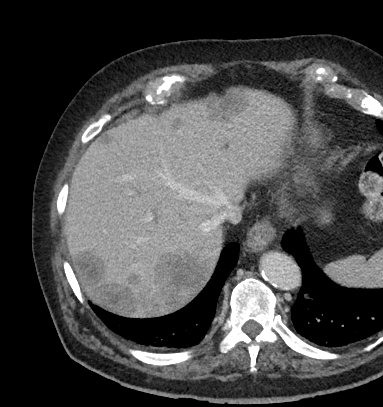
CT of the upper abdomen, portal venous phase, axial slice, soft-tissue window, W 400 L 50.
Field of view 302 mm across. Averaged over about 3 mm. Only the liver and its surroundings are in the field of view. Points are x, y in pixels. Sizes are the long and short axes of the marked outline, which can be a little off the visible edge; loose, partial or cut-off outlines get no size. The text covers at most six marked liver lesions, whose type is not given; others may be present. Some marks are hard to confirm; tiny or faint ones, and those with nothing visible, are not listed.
Five focal liver lesions are marked on this slice. (1) Large poorly enhancing, hypoattenuating mass in the right hepatic lobe, subcapsular, at (178, 277). (2) Ovoid hypoattenuating, poorly enhancing mass, 33 by 24 mm, in the left lobe, abutting the liver capsule, at (222, 107). (3) Rounded poorly enhancing, hypoattenuating lesion, in the right lobe, toward the front, at (107, 138). It is larger on the slices below. (4) Hypoattenuating lesion, 7 by 4 mm, in the liver, at (177, 122). (5) 4 mm hypoattenuating lesion in the left hepatic lobe, at (226, 145). Lesions 4 and 5 are too small to characterize. Lesion 1's attenuation is about 60 HU; the adjacent liver is about 100 HU. It could be a cluster of lesions or two adjacent lesions that have merged.